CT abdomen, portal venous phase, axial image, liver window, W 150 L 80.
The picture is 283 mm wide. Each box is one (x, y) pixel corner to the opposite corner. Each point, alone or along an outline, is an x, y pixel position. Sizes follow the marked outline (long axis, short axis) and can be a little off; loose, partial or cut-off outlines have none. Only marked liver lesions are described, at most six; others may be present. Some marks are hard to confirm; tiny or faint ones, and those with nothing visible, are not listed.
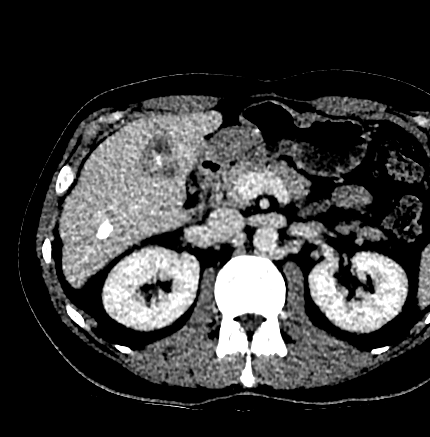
- Findings: Two marked liver lesions are seen on this slice. (1) Hypoattenuating mass, 30 by 26 mm, in the liver, within (138, 135) to (178, 178). (2) Markedly hyperattenuating lesion, 10 by 9 mm, in the right hepatic lobe, within (98, 223) to (111, 237).
- Appearance: Lesion 1's attenuation is about 75 HU; the adjacent liver is about 100 HU. It enhances unevenly, from about 40 to 115 HU.
- Impression: Multiple liver lesions, up to 3.0 cm here.